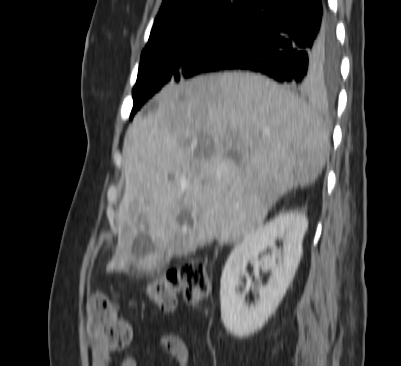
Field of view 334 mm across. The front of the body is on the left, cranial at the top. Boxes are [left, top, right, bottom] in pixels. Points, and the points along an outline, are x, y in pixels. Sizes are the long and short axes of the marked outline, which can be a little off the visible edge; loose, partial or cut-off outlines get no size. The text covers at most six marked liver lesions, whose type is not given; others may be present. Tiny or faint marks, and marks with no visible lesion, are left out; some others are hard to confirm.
CT abdomen with intravenous contrast, portal venous phase, sagittal reconstruction, abdominal window (level 40, width 400 HU).
{"findings": "There are at least eight marked areas on this plane; they are parts of at least seven liver lesions. (1) Large hypoattenuating lesion, mainly in the right lobe, at (236, 144). (2) Hypoattenuating lesion, in the liver, at (142, 246). Only its margin lies in this plane. (3a) Hypoattenuating part, in the right lobe, at (184, 219). Only its margin lies in this plane. (4) Hypoattenuating lesion, 1.8 x 1.0 cm, in the liver, within [141, 99, 157, 116]. (3b) Hypoattenuating part in the right liver lobe, at (180, 244). Only its margin lies in this plane. (5) Hypoattenuating lesion, 0.8 x 0.5 cm, in the liver, within [180, 93, 185, 101]. Lesion 5 is too small to characterize.", "appearance": "Lesion 1's attenuation is about 50 HU; the adjacent liver is about 80 HU. It enhances only in part, measuring from about 25 to 80 HU. It could be a cluster of lesions or two adjacent lesions that have merged.", "impression": "Multiple liver lesions. All are hypoattenuating to the liver."}